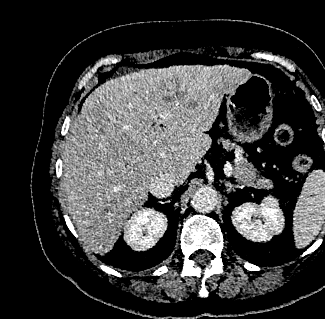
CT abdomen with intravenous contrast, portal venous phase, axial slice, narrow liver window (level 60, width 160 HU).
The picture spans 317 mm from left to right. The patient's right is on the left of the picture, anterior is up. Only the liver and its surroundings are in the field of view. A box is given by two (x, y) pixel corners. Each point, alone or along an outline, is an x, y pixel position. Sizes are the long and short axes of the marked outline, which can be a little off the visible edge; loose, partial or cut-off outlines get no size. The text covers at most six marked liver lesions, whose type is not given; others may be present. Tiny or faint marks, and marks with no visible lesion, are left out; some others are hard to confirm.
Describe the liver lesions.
This slice shows at least three marked areas, which belong to at least two liver lesions. (1a) Hypoattenuating part in the left lobe, at (175, 81). It is larger on the slices below. (1b) Hypoattenuating part, in the left hepatic lobe, at (193, 104). It is larger on the slices below. (2) 6 mm hypoattenuating focal lesion in the left hepatic lobe, within (165, 97)-(170, 101). At this size, lesion 2 is too small to characterize.
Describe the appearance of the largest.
Part 1a measures about 65 HU against about 85 HU in the liver around it.